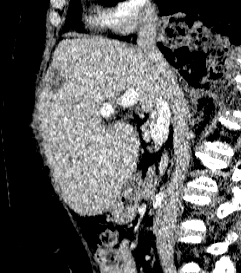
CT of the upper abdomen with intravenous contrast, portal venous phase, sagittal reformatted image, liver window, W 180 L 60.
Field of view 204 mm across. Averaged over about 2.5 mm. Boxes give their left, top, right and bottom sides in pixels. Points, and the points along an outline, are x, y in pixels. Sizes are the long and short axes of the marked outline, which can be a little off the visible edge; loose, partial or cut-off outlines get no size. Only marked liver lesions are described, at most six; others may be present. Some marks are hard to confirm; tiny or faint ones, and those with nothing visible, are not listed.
Findings: There is a hypoattenuating, poorly enhancing focal lesion in the liver, measuring about 20 x 20 mm. It measures about 55 HU against about 90 HU in the liver around it. Its outline runs through (50, 69) (60, 70) (63, 73) (65, 78) (63, 84) (57, 91) (49, 90) (43, 84) (43, 78) (46, 72).
Conclusion: Hypoattenuating, poorly enhancing focal lesion, 2.0 cm, in the liver.